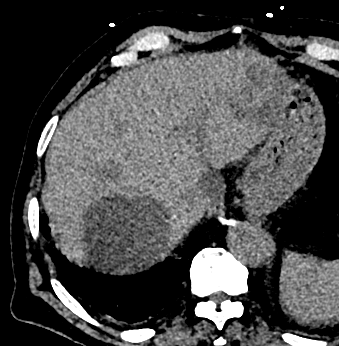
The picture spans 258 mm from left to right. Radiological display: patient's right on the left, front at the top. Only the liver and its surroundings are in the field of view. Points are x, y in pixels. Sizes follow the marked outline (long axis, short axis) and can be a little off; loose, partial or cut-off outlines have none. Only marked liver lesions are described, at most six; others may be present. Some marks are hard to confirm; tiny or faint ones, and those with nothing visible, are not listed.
CT of the upper abdomen, axial image, liver window, W 200 L 40.
This slice shows at least four marked liver lesions. (1) 71 by 64 mm round lesion in the right hepatic lobe, subcapsular, at (121, 234). (2) Lobulated lesion in the left hepatic lobe, at (278, 87). (3) 20 by 17 mm lesion in the liver, subcapsular, at (211, 182). (4) 16 by 13 mm focal lesion in the right lobe, at (111, 170).